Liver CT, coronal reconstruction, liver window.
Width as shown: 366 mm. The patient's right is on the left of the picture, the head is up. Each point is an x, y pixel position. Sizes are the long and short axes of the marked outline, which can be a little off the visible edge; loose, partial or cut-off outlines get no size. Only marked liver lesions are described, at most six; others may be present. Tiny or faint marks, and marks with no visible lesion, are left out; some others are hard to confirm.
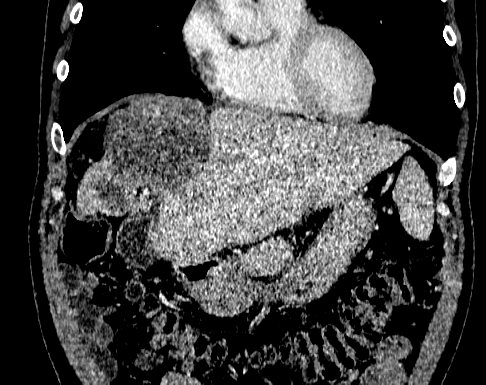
Findings: There is a hypoattenuating lesion mostly in the right hepatic lobe, measuring about 104 by 72 mm. It measures about 40 HU against about 75 HU in the liver around it.
Summary: Hypoattenuating lesion mostly in the right hepatic lobe, up to 10.4 cm here.